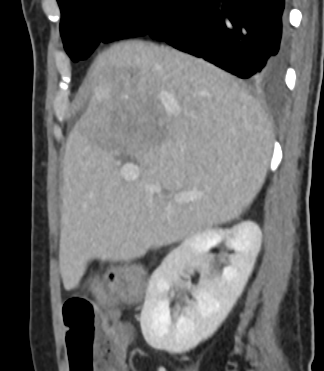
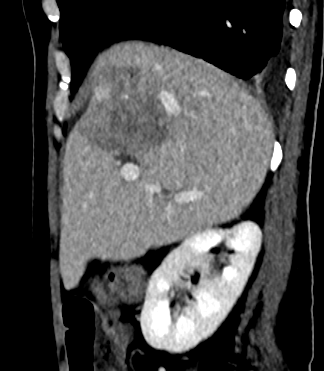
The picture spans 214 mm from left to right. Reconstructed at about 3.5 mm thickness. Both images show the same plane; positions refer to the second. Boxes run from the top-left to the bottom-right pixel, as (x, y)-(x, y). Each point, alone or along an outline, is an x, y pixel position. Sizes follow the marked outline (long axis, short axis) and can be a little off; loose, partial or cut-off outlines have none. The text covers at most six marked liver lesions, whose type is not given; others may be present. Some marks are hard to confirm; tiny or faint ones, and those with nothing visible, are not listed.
CT abdomen with intravenous contrast, portal venous phase, sagittal reformatted image, soft-tissue window, then liver window.
Findings: This plane shows a hypoattenuating mass lesion in the liver, about 6.2 x 6.1 cm. It is hypoattenuating to the liver parenchyma by about 25 HU (75 versus 100 HU). Its edge follows (109, 67) (139, 68) (145, 76) (152, 77) (158, 83) (159, 99) (166, 118) (167, 132) (164, 140) (157, 146) (146, 150) (123, 152) (122, 154) (121, 152) (113, 152) (112, 150) (93, 146) (80, 131) (79, 126) (94, 103) (103, 100) (107, 96) (107, 88) (101, 73).
Impression: Hypoattenuating mass lesion in the liver, up to 6.2 cm here.